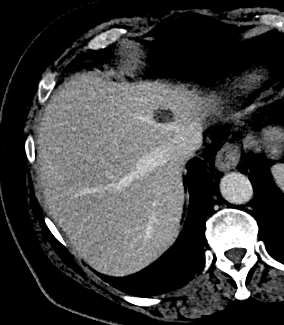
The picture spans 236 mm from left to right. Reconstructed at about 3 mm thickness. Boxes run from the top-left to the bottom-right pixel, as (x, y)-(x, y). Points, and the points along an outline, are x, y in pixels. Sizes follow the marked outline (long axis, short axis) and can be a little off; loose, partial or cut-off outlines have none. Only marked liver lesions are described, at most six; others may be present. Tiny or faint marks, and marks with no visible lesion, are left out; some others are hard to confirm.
CT of the liver, axial slice, liver window, W 200 L 70.
Description: This slice shows a hypoattenuating focal lesion in the liver, about 18 x 13 mm. It measures about 20 HU against about 85 HU in the liver around it. Its margin is well defined. Position: (153, 108)-(173, 122).
Summary: Hypoattenuating focal lesion, 1.8 cm, in the liver.